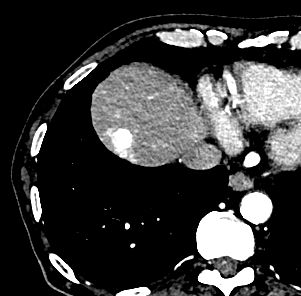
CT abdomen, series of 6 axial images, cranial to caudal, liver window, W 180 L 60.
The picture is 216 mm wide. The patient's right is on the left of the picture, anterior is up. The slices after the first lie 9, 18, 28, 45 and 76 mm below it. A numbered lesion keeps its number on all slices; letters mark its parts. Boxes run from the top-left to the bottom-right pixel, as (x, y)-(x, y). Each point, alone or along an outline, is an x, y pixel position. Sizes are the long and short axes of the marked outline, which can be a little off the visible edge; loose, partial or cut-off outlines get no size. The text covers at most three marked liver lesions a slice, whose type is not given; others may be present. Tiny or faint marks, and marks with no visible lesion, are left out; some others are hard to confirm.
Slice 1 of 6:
(1) An oval hyperattenuating lesion is seen in the right hepatic lobe, abutting the liver capsule; it measures about 19 by 14 mm on this slice. Location on the image: (112, 130)-(130, 156).
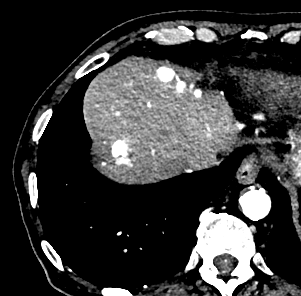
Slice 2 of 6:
This slice shows four marked areas, which belong to three liver lesions. (1) Hyperattenuating focal lesion, 19 by 13 mm, in the right liver lobe, within (111, 141)-(130, 165). (2a) 13 by 11 mm round hyperattenuating part in the liver, within (158, 68)-(174, 82). (3) Hyperattenuating lesion, 8 mm, in the left lobe, within (193, 89)-(203, 98).
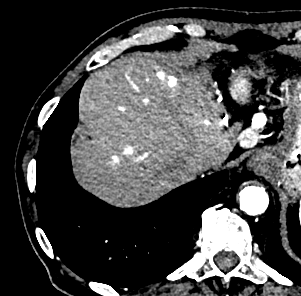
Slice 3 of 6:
This slice shows four marked areas, which belong to two liver lesions. (1a) Hyperattenuating part, 8 mm, in the right hepatic lobe, within (124, 146)-(133, 156). (1b) Hyperattenuating part, 8 mm, in the right lobe, within (112, 156)-(121, 165). (2a) 8 mm hyperattenuating part in the liver, within (155, 71)-(164, 80).
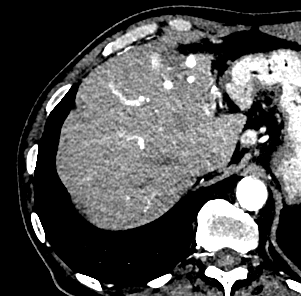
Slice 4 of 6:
Three focal liver lesions are marked on this slice. (4) Markedly hyperattenuating lesion, 9 mm, in the left lobe, abutting the liver capsule, within (186, 56)-(195, 67). (5) Hyperattenuating focal lesion, 8 mm, in the liver, within (163, 80)-(173, 89). (6) Hyperattenuating lesion, 8 mm, in the left lobe, within (186, 75)-(195, 84). At this size, all are too small to characterize.
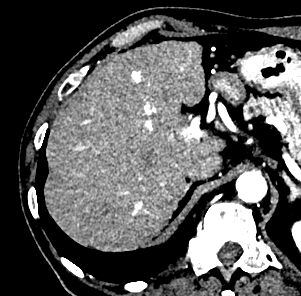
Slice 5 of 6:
(7) There is a hyperattenuating lesion in the liver, measuring about 9 mm. At this size it is too small to characterize. Location on the image: (132, 71)-(141, 83).
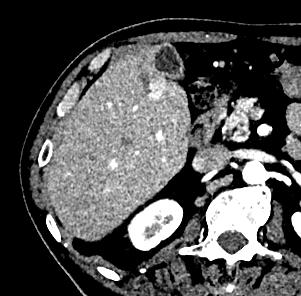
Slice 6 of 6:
This slice shows two marked areas that join into one lesion outside it. (8a) Hyperattenuating part, 16 by 11 mm, in the liver, within (150, 78)-(164, 99). (8b) Hypoattenuating part, in the liver, at (145, 77). Part 8a's attenuation is about 120 HU; the adjacent liver is about 85 HU.
IMPRESSION: These slices show eight marked liver lesions in both lobes. The largest by volume is 1.9 x 2.7 x 2.7 cm in extent (transverse x anteroposterior x craniocaudal), about 4 mL.